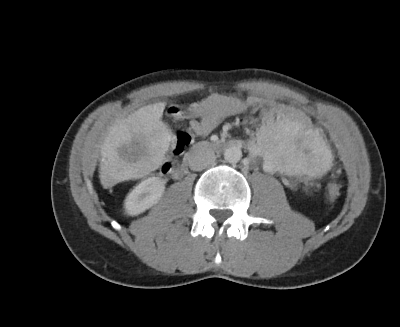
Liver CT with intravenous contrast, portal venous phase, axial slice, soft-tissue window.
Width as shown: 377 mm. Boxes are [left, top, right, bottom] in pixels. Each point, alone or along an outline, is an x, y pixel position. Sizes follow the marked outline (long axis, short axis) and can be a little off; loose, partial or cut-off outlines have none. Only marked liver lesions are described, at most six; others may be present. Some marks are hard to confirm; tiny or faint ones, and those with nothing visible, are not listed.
- Findings: There is a lesion in the right liver lobe, measuring about 3.3 x 2.9 cm.
- Position: 135,133 141,133 146,136 151,151 151,155 147,159 144,160 140,160 137,162 128,162 119,156 117,149 120,145 129,141.
- Impression: Lesion in the right liver lobe, up to 3.3 cm here.